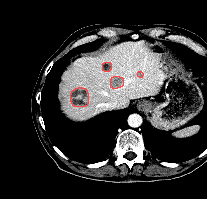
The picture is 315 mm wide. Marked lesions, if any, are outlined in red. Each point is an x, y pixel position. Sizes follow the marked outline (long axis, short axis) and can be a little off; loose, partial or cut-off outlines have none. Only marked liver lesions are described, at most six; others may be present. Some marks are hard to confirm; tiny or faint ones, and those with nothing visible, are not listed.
Portal venous abdominal CT, transverse slice, narrow liver window (level 80, width 150 HU).
This slice shows four marked liver lesions. (1) Hypoattenuating lesion, 2.9 x 2.8 cm, mainly in the right lobe, at (79, 97). (2) Hypoattenuating lesion, 2.0 x 1.7 cm, mainly in the left lobe, at (116, 82). (3) Poorly enhancing, hypoattenuating focal lesion, 1.4 x 1.3 cm, in the left liver lobe, at (107, 66). (4) Hypoattenuating lesion, 0.8 cm, in the left lobe, at (140, 74). Lesion 4 is too small to characterize. Lesion 1's attenuation is about 60 HU; the adjacent liver is about 110 HU.